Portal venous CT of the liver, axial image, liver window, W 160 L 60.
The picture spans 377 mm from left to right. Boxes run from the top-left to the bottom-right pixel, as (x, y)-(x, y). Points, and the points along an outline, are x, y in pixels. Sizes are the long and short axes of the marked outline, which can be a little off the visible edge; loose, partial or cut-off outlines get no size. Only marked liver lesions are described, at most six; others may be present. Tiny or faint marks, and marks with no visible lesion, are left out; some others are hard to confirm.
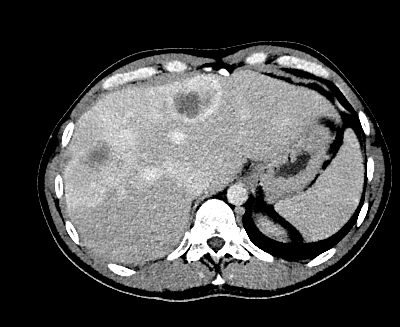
Two marked liver lesions are seen on this slice. (1) Heterogeneously enhancing mass, in the right liver lobe, at (93, 157). (2) Hypoattenuating lesion mainly in the left lobe, at (191, 104).